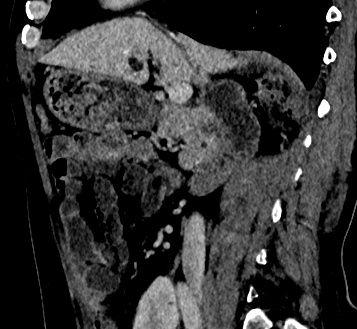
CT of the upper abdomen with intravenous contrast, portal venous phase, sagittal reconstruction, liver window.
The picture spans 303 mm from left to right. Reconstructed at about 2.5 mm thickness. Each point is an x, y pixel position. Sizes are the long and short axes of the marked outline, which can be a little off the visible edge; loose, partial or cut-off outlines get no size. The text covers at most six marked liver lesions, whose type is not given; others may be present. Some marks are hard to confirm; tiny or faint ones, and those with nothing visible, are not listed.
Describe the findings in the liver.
An oval hypoattenuating lesion is seen in the liver; it measures about 14 x 10 mm on this plane.
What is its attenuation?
Its attenuation is about 10 HU; the adjacent liver is about 100 HU. It is well circumscribed.
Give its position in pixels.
Position: (136, 65).